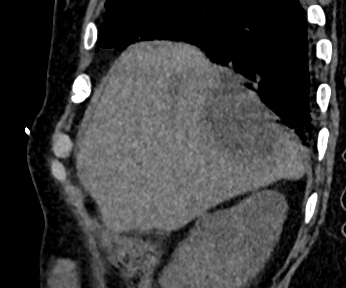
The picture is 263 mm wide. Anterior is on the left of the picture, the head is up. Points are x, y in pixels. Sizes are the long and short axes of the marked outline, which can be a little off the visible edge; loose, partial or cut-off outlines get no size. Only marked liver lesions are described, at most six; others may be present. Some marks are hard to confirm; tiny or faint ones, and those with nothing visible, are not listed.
CT of the upper abdomen, sagittal reformat, soft-tissue window.
At least two marked liver lesions are seen on this plane. (1) 7.9 x 4.9 cm lesion in the right liver lobe, abutting the liver capsule, at (239, 126). (2) Lesion, 2.1 x 1.1 cm, in the right hepatic lobe, at (176, 81).